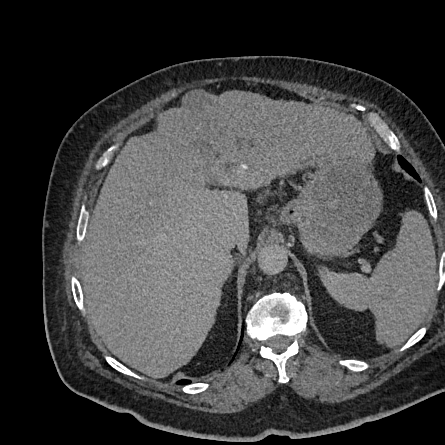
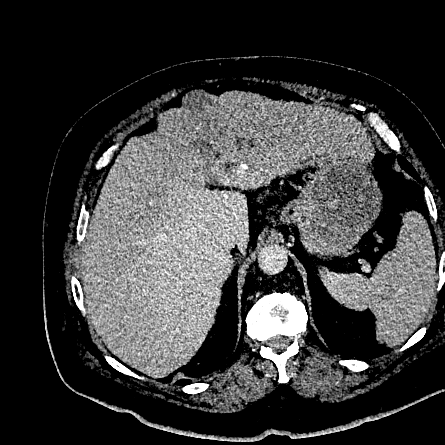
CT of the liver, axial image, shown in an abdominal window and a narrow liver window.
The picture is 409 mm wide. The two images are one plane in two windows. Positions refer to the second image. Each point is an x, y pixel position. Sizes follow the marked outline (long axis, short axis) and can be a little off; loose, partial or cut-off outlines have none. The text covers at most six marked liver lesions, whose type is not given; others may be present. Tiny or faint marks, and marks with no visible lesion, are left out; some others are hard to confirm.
- Findings: This slice shows a lesion in the liver, subcapsular, about 21 by 18 mm.
- Impression: Lesion, 2.1 cm, in the liver.